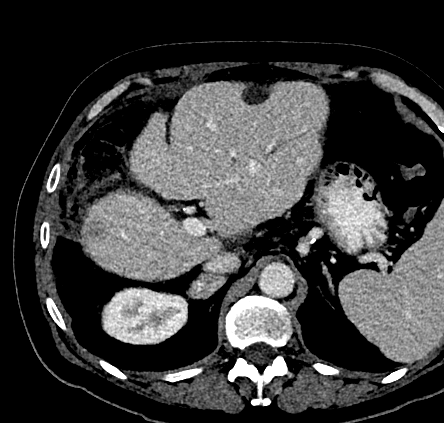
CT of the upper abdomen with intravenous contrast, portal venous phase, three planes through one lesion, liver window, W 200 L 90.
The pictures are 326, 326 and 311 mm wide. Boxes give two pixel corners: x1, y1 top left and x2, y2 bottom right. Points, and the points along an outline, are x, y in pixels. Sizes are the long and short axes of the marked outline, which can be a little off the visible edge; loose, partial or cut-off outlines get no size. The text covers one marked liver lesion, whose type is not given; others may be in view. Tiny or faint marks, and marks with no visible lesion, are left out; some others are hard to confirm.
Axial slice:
There is a rounded hypoattenuating lesion in the left lobe, subcapsular, measuring about 20 by 17 mm. It is hypoattenuating to the liver parenchyma by about 85 HU (20 versus 105 HU). It is well circumscribed. Its edge follows 254,82 260,82 266,85 268,96 264,101 260,103 248,104 243,99 243,90 248,84.
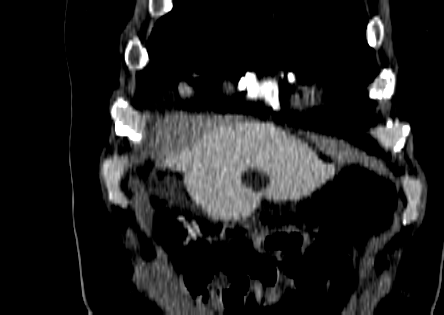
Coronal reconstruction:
21 by 18 mm. Its edge follows 248,167 255,167 256,172 265,172 265,175 268,176 267,187 264,187 263,191 250,191 250,188 245,187 245,184 242,183 243,172 247,172.
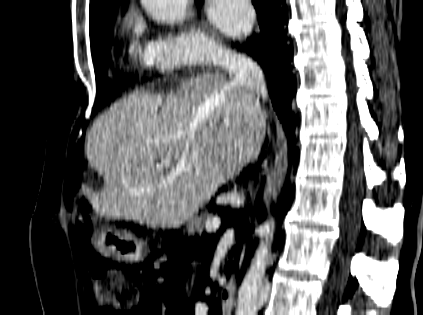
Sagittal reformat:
20 by 15 mm. Its outline runs through 88,167 94,167 94,171 99,172 99,175 103,176 104,187 102,188 102,191 90,191 90,188 85,187 85,184 82,183 83,172 87,172.
Impression: Rounded hypoattenuating lesion in the left lobe.